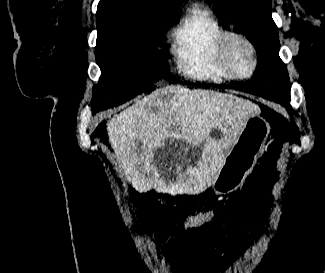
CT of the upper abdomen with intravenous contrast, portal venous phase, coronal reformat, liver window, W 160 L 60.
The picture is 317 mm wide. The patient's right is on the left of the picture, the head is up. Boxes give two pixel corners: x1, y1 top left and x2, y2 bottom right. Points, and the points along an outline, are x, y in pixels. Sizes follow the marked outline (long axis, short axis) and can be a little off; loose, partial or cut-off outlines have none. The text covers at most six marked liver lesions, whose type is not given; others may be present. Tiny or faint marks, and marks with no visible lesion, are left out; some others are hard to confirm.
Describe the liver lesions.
Four focal liver lesions are marked on this plane. (1) Large poorly enhancing, hypoattenuating lesion, mostly in the left hepatic lobe, at (174, 157). (2) Round hypoattenuating focal lesion, 14 x 12 mm, in the left hepatic lobe, outline 213,128 219,128 220,129 223,134 221,138 215,139 210,135 210,132. (3) 13 x 8 mm hypoattenuating lesion in the left hepatic lobe, outline 163,92 171,92 172,96 169,99 166,100 162,99 160,97 160,95. (4) Hypoattenuating, poorly enhancing lesion, 11 x 9 mm, in the left hepatic lobe, outline 153,105 159,106 159,111 158,112 151,113 149,111 150,106.
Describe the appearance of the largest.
Lesion 1 is hypoattenuating to the liver parenchyma by about 45 HU (40 versus 85 HU). It could be a cluster of lesions or two adjacent lesions that have merged.